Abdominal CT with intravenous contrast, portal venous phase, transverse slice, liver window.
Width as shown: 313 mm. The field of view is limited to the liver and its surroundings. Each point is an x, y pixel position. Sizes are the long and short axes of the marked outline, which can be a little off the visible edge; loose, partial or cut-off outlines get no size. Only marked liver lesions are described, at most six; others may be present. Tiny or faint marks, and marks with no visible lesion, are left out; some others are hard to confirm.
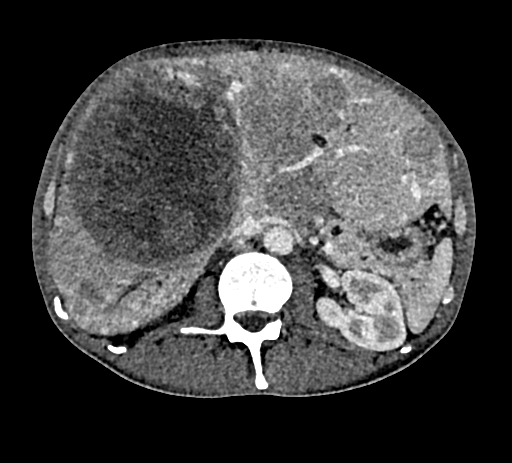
FINDINGS: There are five marked areas on this slice; they are parts of three liver lesions. (1a) Round poorly enhancing, hypoattenuating part, 13.0 x 10.8 cm, in the liver, at (152, 179). (1b) Hypoattenuating part, 7.0 x 5.9 cm, in the left lobe, at (279, 120). (1c) 4.2 x 3.2 cm oval hypoattenuating part in the liver, at (300, 196). (2) Hypoattenuating focal lesion, 2.4 x 2.0 cm, in the left lobe, at (419, 143). (3) Hypoattenuating focal lesion in the right lobe, at (89, 293). This slice passes near its upper end. Part 1a measures about 45 HU against about 95 HU in the liver around it.
IMPRESSION: Multiple liver lesions in both lobes, up to 13.0 cm here. All are hypoattenuating to the liver.